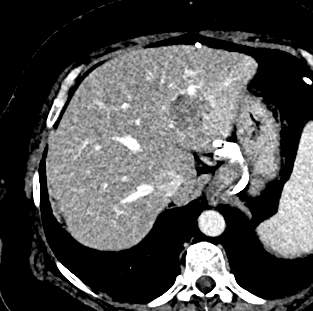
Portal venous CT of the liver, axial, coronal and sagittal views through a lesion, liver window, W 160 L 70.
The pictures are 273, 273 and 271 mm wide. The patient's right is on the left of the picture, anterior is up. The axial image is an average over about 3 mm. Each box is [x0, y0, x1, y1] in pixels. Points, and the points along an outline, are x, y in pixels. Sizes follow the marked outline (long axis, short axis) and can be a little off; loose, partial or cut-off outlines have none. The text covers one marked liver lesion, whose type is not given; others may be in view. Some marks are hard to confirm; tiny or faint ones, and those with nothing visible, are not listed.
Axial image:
Hypoattenuating lesion in the left liver lobe, about 38 by 30 mm. It measures about 70 HU against about 95 HU in the liver around it. Location on the image: [168, 95, 210, 128].
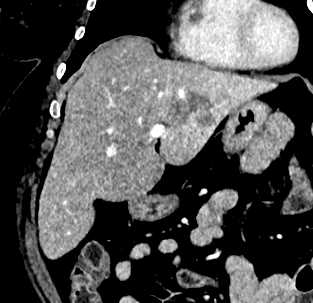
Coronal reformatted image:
43 by 32 mm. It lies within [168, 91, 214, 125].
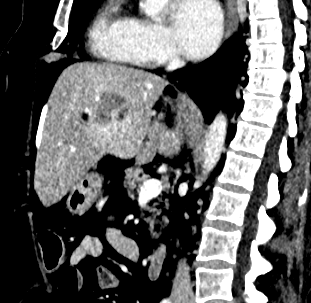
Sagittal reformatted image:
32 by 30 mm. Its bounding box is [95, 92, 127, 124].
IMPRESSION: The lesion is 4.1 x 3.0 x 3.1 cm in extent (transverse x anteroposterior x craniocaudal), about 18 mL.